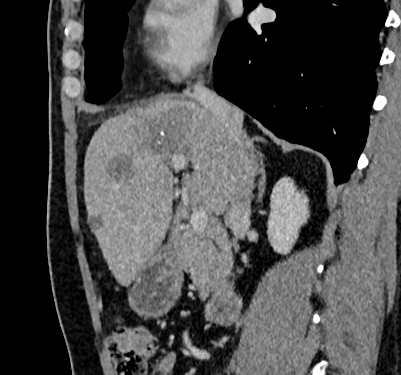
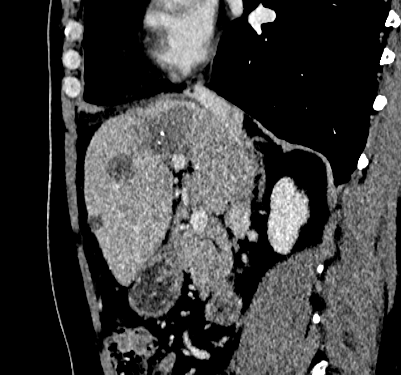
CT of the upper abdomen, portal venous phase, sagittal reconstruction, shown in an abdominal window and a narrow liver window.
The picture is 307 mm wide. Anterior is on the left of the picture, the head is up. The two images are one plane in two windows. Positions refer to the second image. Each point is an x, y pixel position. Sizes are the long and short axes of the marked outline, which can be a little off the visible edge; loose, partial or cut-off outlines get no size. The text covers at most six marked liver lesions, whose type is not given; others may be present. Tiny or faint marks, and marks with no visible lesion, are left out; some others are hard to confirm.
This plane shows three marked areas, which belong to two liver lesions. (1a) Hypoattenuating part in the liver, at (164, 136). Only its margin lies in this plane. (1b) Rounded hypoattenuating, poorly enhancing part in the liver, at (120, 167). This plane passes near its edge. (2) 11 x 11 mm hypoattenuating lesion in the liver, abutting the liver capsule, at (96, 222). Part 1a is hypoattenuating to the liver parenchyma by about 30 HU (55 versus 85 HU).